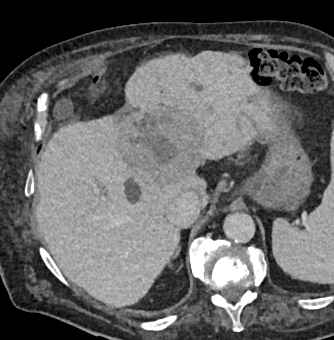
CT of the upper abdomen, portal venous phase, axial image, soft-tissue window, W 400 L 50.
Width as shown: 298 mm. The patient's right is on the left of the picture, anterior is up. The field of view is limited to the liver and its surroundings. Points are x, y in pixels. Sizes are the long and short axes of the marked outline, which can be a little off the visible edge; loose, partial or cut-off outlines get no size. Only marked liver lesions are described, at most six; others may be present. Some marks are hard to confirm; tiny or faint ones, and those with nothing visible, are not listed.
Description: This slice shows two marked liver lesions. (1) 88 by 76 mm hypoattenuating lesion in the liver, at (164, 146). (2) Ovoid hypoattenuating lesion, 21 by 14 mm, in the right liver lobe, at (132, 190). Lesion 1 is hypoattenuating to the liver parenchyma by about 30 HU (70 versus 100 HU). It is partially enhancing, ranging from about 30 to 90 HU.
Conclusion: Two liver lesions in both lobes, the largest 8.8 cm on this slice.